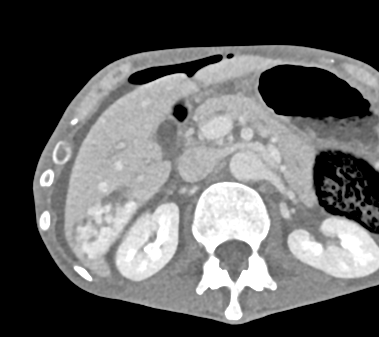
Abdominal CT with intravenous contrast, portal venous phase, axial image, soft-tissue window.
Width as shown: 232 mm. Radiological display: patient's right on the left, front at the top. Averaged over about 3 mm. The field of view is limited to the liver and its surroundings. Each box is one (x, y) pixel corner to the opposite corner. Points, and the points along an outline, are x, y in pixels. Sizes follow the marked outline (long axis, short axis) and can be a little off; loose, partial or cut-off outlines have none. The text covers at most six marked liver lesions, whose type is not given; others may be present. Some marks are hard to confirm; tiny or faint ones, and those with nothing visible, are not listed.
On this image: A heterogeneously enhancing mass is seen in the right lobe, posteriorly. Its values run from about 60 to 200 HU. Location on the image: (109, 214).
IMPRESSION: Heterogeneously enhancing mass in the right lobe.